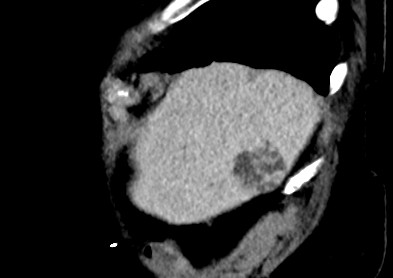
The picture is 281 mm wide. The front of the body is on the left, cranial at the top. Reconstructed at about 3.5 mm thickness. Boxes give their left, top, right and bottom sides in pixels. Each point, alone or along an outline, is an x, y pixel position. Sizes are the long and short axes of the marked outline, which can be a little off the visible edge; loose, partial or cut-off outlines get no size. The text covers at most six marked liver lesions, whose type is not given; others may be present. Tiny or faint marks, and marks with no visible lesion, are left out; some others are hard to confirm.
Portal venous CT of the liver, sagittal reconstruction, liver window.
Findings: Hypoattenuating lesion in the right lobe, about 38 by 31 mm. It measures about 55 HU against about 105 HU in the liver around it. It enhances only in part, measuring from about 30 to 85 HU. Location on the image: left=233, top=141, right=285, bottom=189.
Conclusion: Hypoattenuating lesion in the right lobe, 3.8 cm on this plane.